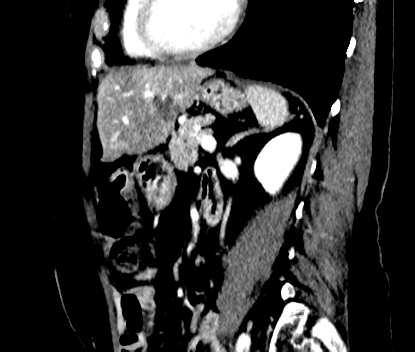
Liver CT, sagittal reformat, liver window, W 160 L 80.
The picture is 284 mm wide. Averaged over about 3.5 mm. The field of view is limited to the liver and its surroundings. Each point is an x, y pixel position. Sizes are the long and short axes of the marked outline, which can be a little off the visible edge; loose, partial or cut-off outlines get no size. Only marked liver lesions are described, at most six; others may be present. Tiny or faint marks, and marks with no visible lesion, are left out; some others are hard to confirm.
On this image: A hypoattenuating lesion is seen in the left lobe; it measures about 18 x 13 mm on this plane. It is hypoattenuating to the liver parenchyma by about 35 HU (60 versus 95 HU).
Impression: Hypoattenuating lesion in the left lobe, up to 1.8 cm here.